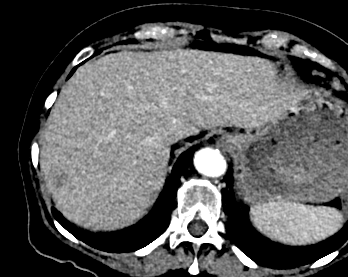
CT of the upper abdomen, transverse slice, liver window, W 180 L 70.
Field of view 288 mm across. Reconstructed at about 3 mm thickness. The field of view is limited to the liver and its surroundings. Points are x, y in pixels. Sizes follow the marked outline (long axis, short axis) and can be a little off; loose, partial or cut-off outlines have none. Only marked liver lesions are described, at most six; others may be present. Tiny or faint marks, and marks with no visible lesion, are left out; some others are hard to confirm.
Hypoattenuating lesion in the right hepatic lobe, about 1.4 x 1.2 cm. Its attenuation is about 65 HU; the adjacent liver is about 85 HU. Location on the image: (60, 179).